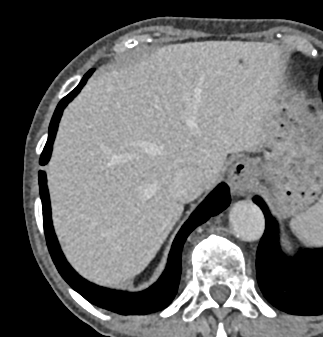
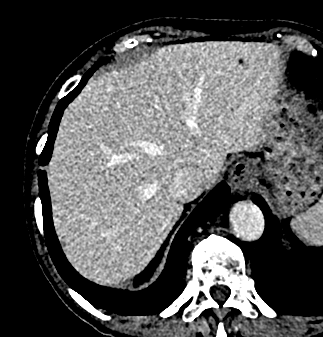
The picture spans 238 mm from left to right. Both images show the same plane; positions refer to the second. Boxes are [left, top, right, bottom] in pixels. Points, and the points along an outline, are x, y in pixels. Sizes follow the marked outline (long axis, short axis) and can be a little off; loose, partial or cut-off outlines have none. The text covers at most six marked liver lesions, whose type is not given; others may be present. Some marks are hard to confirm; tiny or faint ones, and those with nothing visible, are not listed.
CT of the liver, portal venous phase, axial slice, soft-tissue window, then liver window.
- Findings: Hypoattenuating lesion in the left lobe, about 5 mm. It is too small to characterize.
- Position: Its bounding box is [238, 59, 243, 64].
- Impression: Hypoattenuating lesion in the left lobe, 5 mm on this slice.